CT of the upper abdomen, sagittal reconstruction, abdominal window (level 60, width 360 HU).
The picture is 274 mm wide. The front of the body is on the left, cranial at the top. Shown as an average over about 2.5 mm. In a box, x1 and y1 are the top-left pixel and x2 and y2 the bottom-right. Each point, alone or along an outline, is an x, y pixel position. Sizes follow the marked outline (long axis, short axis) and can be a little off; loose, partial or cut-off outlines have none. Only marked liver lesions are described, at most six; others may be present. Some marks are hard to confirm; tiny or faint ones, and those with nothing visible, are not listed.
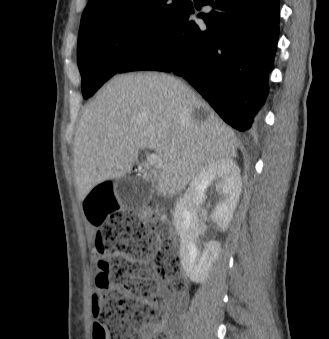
On this image: There is a rounded hypoattenuating lesion in the liver, measuring about 1.6 x 1.5 cm. Its attenuation is about 35 HU; the adjacent liver is about 90 HU. Its margin is well defined. Its outline runs through 197,107 204,107 209,110 208,118 203,123 200,124 195,123 191,115 193,109.
Impression: Rounded hypoattenuating lesion, 1.6 cm, in the liver.